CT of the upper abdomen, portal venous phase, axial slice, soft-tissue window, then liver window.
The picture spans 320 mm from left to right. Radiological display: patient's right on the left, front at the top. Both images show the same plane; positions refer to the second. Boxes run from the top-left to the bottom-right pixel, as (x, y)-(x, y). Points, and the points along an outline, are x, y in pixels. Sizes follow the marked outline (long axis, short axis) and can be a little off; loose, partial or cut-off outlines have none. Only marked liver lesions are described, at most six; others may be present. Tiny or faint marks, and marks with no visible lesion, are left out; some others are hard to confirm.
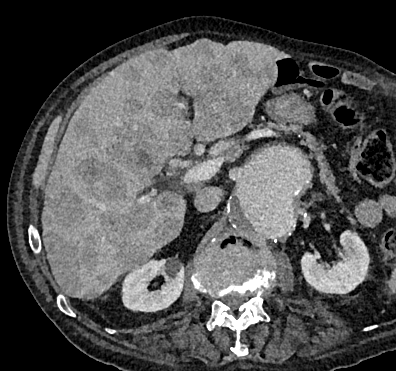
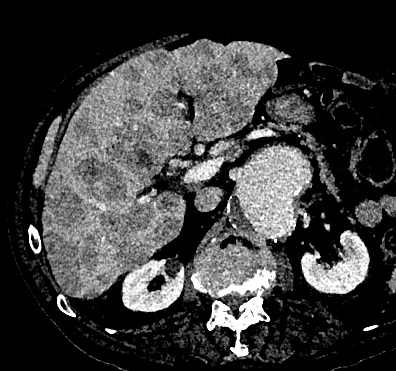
FINDINGS: There are at least 11 marked areas on this slice; they are parts of at least two liver lesions. (1a) Large hypoattenuating part mainly in the right lobe, at (101, 179). (1b) Large lobulated slightly hypoattenuating part in the left lobe, at (223, 100). (1c) Large hypoattenuating part, in the right lobe, at (164, 216). (1d) Large hypoattenuating part, in the right lobe, at (68, 261). (1e) 22 by 20 mm round hypoattenuating part in the liver, outline (162, 91) (169, 91) (173, 93) (175, 97) (175, 110) (170, 114) (163, 115) (155, 112) (152, 109) (152, 101) (154, 96). (1f) Hypoattenuating part, in the left lobe, abutting the liver capsule, at (205, 49). Part 1a's attenuation is about 70 HU; the adjacent liver is about 95 HU. It could be a cluster of lesions or two adjacent lesions that have merged.
Summary: Multiple liver lesions in both lobes. All are hypoattenuating to the liver.